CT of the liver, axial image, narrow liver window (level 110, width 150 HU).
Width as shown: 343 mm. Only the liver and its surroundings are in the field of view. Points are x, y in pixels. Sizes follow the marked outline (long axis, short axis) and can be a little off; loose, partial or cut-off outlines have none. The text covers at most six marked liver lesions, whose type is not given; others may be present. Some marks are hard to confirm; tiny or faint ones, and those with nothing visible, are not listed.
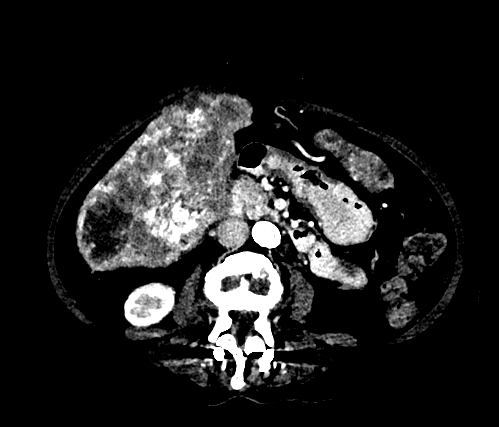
FINDINGS: This slice shows two marked areas that join into one lesion outside it. (1a) Large heterogeneous part, in the liver, at (163, 195). (1b) Hypoattenuating part, in the left liver lobe, at (369, 170). Part 1a is heterogeneous, ranging from about 40 to 185 HU. It contains markedly hyperattenuating material (over 300 HU).